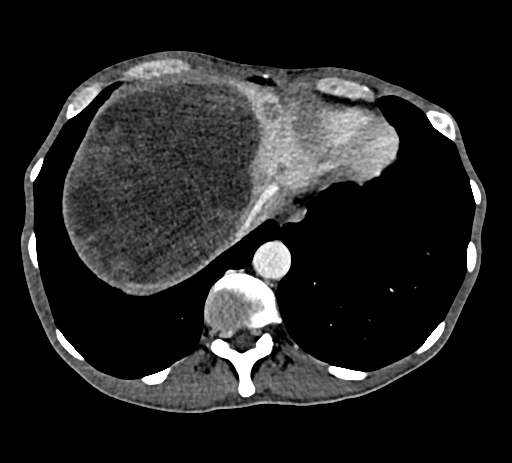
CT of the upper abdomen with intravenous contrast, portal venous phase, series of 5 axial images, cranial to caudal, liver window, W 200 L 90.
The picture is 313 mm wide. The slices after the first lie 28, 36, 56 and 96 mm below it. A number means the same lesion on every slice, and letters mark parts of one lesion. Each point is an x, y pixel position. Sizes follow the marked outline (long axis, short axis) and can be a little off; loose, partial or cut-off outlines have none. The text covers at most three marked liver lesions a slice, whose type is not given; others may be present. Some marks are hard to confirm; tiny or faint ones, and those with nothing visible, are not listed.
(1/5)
This slice shows four marked areas, which belong to three liver lesions. (1a) 14.0 x 11.0 cm hypoattenuating, poorly enhancing part in the liver, subcapsular, at (166, 175). (2) Hypoattenuating mass in the left hepatic lobe, at (308, 125). It is larger on the slices below. (3) Rounded hypoattenuating lesion, 1.2 x 1.1 cm, in the left hepatic lobe, at (271, 110). Part 1a measures about 35 HU against about 110 HU in the liver around it.
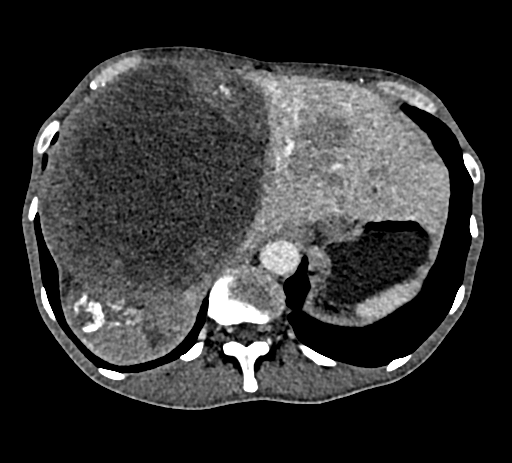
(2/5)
Two marked liver lesions are seen on this slice. (1) Ovoid hypoattenuating lesion, 18.7 x 12.4 cm, in the liver, at (160, 181). (2) Hypoattenuating lesion, in the left hepatic lobe, at (319, 137). Lesion 1 measures about 40 HU against about 100 HU in the liver around it. Its attenuation is heterogeneous, from about 20 to 80 HU.
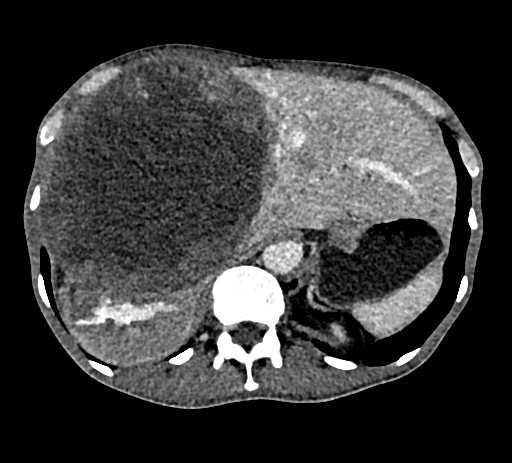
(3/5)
Two focal liver lesions are marked on this slice. (1) Large hypoattenuating, poorly enhancing lesion in the liver, at (150, 183). (2) Lesion in the left lobe, at (307, 159). It is larger on the slices above. Lesion 1 is hypoattenuating to the liver parenchyma by about 60 HU (40 versus 100 HU).
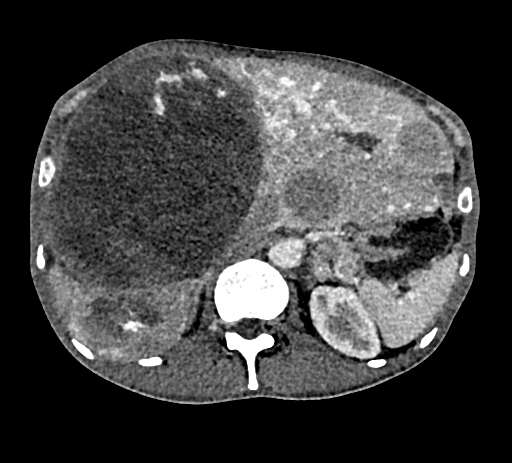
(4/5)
There are at least three marked areas on this slice; they are parts of at least two liver lesions. (1) Large lobulated hypoattenuating lesion, in the liver, at (159, 172). (4a) 3.0 x 2.5 cm rounded hypoattenuating part in the left hepatic lobe, at (419, 142). (4b) Hypoattenuating part, in the left hepatic lobe, at (447, 185). Lesion 1 measures about 40 HU against about 100 HU in the liver around it. It is partially enhancing, ranging from about 20 to 80 HU.
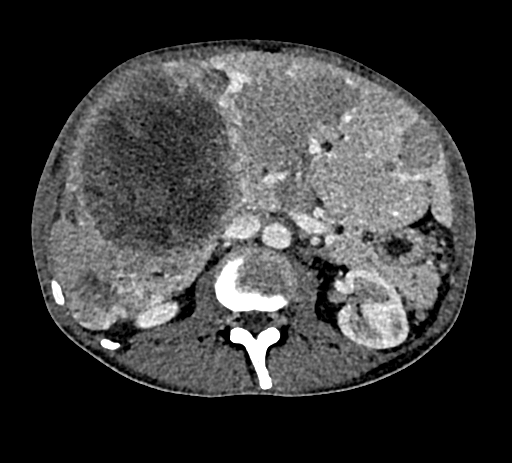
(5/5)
There are five marked areas on this slice; they are parts of three liver lesions. (1a) 12.9 x 9.2 cm hypoattenuating part in the liver, at (154, 173). (1b) Hypoattenuating part, 7.7 x 5.8 cm, in the left hepatic lobe, at (281, 115). (5) Lobulated hypoattenuating mass in the right lobe, at (96, 294). Part 1a measures about 45 HU against about 100 HU in the liver around it. It is partially enhancing, ranging from about 20 to 75 HU.
Impression: These slices show five marked liver lesions in both lobes.